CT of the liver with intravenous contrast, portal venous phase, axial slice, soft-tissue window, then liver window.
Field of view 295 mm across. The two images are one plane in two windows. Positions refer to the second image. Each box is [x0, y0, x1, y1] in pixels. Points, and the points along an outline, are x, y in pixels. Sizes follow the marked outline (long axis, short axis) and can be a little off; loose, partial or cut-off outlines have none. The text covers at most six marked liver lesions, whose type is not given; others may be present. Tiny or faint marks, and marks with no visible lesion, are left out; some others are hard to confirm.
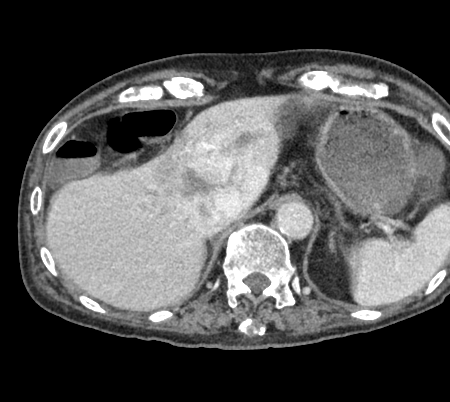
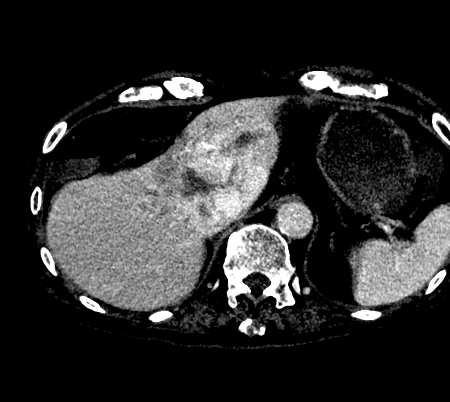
FINDINGS: This slice shows a large lesion with heterogeneous enhancement in the liver. Its values run from about 75 to 200 HU. Position: (216, 175).
Summary: Large lesion with heterogeneous enhancement in the liver on this slice.